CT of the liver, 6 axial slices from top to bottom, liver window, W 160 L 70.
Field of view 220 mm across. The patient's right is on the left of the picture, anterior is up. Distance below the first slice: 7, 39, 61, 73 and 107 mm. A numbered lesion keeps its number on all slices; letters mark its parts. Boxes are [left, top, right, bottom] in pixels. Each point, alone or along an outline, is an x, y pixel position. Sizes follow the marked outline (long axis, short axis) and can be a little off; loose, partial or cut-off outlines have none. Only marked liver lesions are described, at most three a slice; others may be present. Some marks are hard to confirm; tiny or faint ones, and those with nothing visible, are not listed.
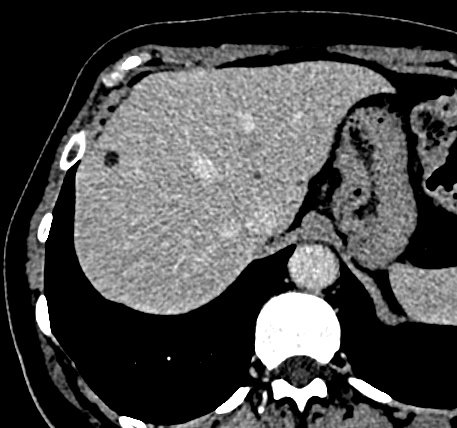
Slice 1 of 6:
(1) There is a hypoattenuating lesion in the right hepatic lobe, measuring about 0.8 cm. It is too small to characterize. Location on the image: [104, 151, 118, 166].
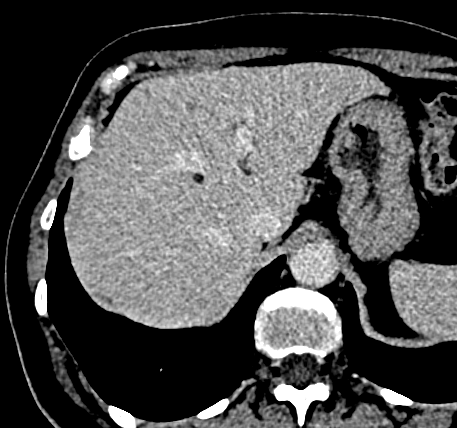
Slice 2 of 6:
(2) There is a hypoattenuating lesion in the liver, measuring about 0.6 cm. At this size it is too small to characterize. It lies within [193, 174, 203, 183].
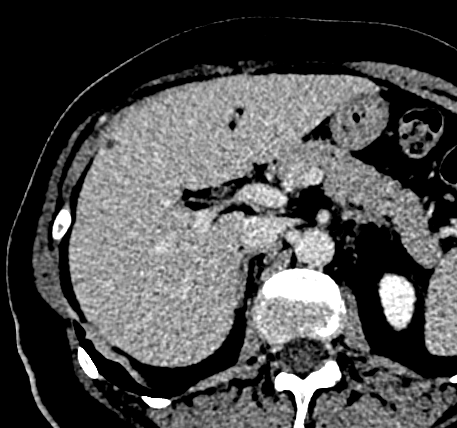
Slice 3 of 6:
(3) Hypoattenuating lesion in the right lobe, anteriorly, about 0.6 cm. At this size it is too small to characterize. Location on the image: [105, 139, 115, 149].
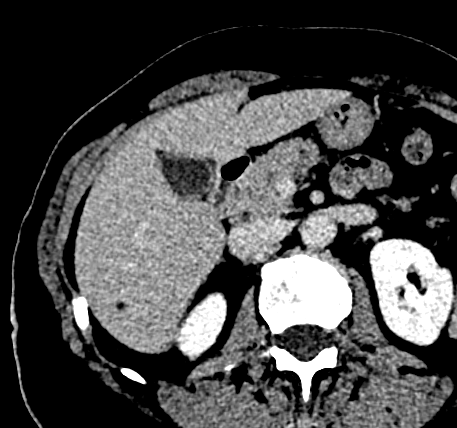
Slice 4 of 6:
(4) This slice shows a hypoattenuating focal lesion in the right liver lobe, posteriorly, about 0.6 cm. It is too small to characterize. Its bounding box is [115, 301, 126, 311].
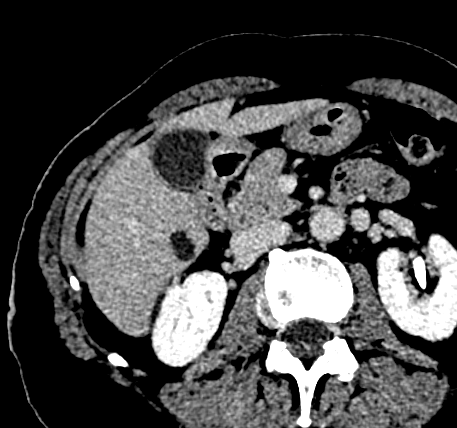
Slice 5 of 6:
(5) This slice shows an ovoid hypoattenuating lesion in the right lobe, about 1.4 x 1.1 cm. It is hypoattenuating to the liver parenchyma by about 80 HU (5 versus 85 HU). It is well defined. Position: [170, 231, 194, 258].
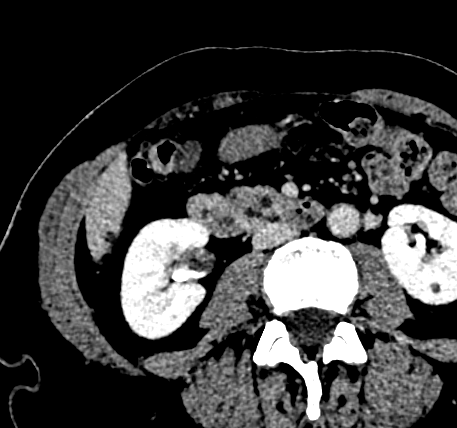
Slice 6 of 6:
(6) Hypoattenuating focal lesion in the right lobe, subcapsular, about 0.6 x 0.4 cm. At this size it is too small to characterize. Location on the image: [105, 232, 115, 243].
Summary: These slices show six marked liver lesions. The largest spans 12 mm transverse, 13 mm anteroposterior and 10 mm craniocaudal, volume about 0.88 mL.